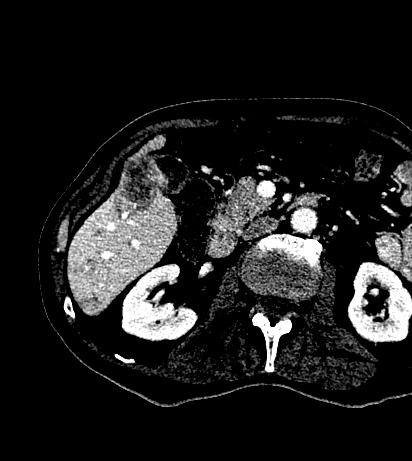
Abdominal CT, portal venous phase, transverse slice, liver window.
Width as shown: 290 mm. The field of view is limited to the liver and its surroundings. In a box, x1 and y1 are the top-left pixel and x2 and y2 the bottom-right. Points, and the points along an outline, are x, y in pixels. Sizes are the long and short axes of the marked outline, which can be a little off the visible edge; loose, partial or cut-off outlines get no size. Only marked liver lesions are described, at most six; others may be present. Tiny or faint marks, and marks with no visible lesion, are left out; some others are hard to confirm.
Findings: Two marked liver lesions are seen on this slice. (1) Oval poorly enhancing, hypoattenuating lesion, 38 x 23 mm, in the right lobe, outline 135,157 143,157 148,160 150,164 148,179 154,193 152,203 148,208 142,210 137,209 121,194 125,167 127,163. (2) Hypoattenuating lesion, in the right hepatic lobe, toward the back, at (93, 301). It is larger on the slices above. Lesion 1's attenuation is about 60 HU; the adjacent liver is about 115 HU.
Conclusion: Multiple liver lesions in the right lobe, up to 3.8 cm here.